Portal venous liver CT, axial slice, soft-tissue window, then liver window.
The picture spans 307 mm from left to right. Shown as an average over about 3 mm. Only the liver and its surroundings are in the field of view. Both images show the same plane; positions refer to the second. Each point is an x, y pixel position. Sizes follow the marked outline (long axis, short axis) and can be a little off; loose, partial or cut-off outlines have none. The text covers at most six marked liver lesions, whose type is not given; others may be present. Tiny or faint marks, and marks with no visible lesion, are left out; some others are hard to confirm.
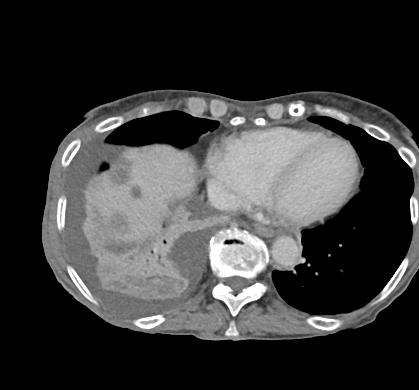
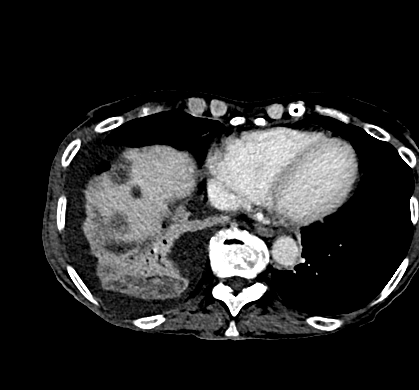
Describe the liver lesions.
This slice shows three marked areas that join into one lesion outside it. (1a) Poorly enhancing, hypoattenuating part, in the right liver lobe, at (120, 173). It is larger on the slices below. (1b) Rounded poorly enhancing, hypoattenuating part, in the right lobe, at (118, 223). This slice passes near its upper end. (1c) Hypoattenuating part, in the right hepatic lobe, at (136, 192). It is larger on the slices below.
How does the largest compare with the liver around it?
Part 1a is hypoattenuating to the liver parenchyma by about 50 HU (50 versus 100 HU).